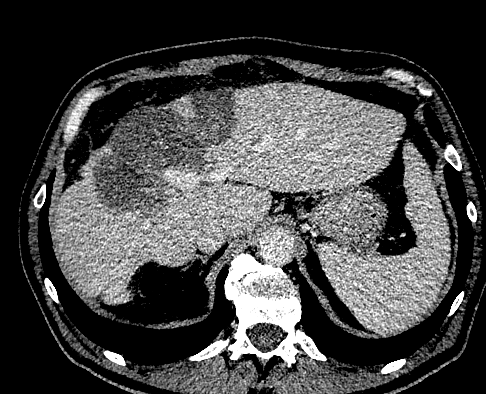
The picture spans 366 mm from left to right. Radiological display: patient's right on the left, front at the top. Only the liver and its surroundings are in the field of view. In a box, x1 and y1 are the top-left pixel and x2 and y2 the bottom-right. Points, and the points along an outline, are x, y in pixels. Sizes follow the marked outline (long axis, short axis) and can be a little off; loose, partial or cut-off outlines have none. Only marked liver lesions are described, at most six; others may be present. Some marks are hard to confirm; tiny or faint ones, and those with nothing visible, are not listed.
CT of the upper abdomen, axial image, narrow liver window (level 60, width 160 HU).
Description: This slice shows a lobulated hypoattenuating lesion in the liver, subcapsular, about 128 by 65 mm overall. Its attenuation is about 35 HU; the adjacent liver is about 80 HU. Its outline is notched, as when neighboring lesions touch. Its outline runs through 201,90 232,93 235,123 229,137 204,148 200,169 166,169 162,175 166,203 150,214 117,211 103,203 95,190 93,169 108,150 119,123 145,107 167,108 189,117 191,95.
Summary: Lobulated hypoattenuating lesion, 12.8 cm, in the liver.